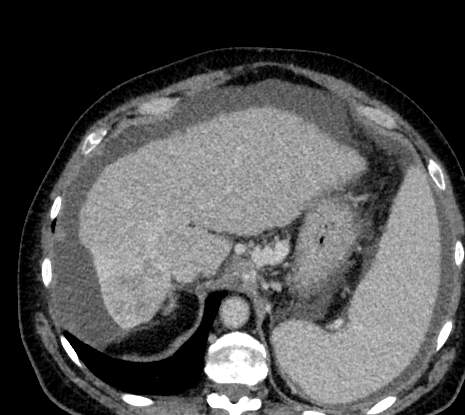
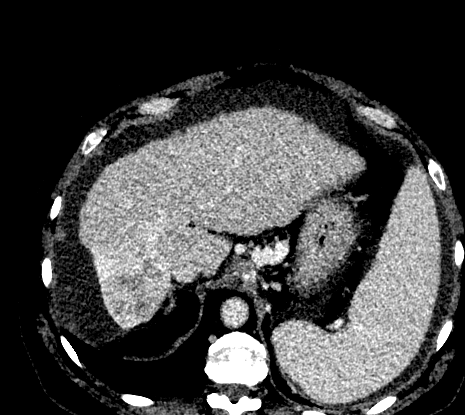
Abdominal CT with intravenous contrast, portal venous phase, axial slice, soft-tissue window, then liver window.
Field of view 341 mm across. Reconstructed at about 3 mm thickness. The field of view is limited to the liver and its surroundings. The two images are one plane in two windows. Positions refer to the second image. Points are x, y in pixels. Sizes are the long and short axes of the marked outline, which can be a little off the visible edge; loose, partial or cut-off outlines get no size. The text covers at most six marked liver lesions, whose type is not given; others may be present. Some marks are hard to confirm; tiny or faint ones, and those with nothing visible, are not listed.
There is a round hypoattenuating lesion in the right liver lobe, posteriorly, measuring about 4.8 x 4.0 cm. It is hypoattenuating to the liver parenchyma by about 20 HU (100 versus 120 HU).